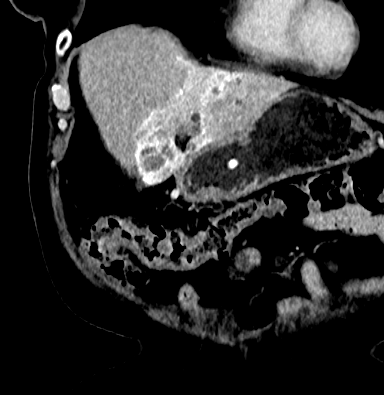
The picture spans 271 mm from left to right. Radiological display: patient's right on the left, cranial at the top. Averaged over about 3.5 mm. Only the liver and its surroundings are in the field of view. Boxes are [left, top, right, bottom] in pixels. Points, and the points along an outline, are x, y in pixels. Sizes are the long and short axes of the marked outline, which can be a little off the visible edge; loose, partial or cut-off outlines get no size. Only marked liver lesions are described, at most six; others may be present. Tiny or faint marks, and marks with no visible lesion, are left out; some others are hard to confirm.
Abdominal CT, coronal reformat, liver window.
FINDINGS: A hypoattenuating focal lesion is seen in the liver. It measures about 65 HU against about 90 HU in the liver around it. Its attenuation is heterogeneous, from about 45 to 120 HU. Position: (155, 157).
IMPRESSION: Hypoattenuating focal lesion in the liver on this plane.